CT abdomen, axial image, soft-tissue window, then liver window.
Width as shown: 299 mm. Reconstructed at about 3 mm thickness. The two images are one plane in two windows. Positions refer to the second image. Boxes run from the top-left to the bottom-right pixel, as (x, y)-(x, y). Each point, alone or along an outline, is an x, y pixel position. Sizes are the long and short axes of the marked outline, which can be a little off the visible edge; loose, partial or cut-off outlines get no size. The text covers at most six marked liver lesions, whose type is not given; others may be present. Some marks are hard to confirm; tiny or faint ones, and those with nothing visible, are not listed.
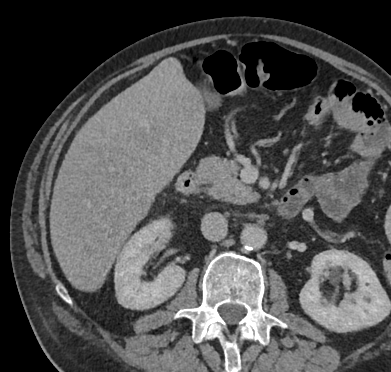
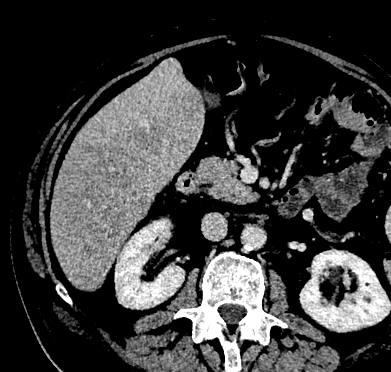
A mildly hypoattenuating focal lesion is seen in the liver. It is hypoattenuating to the liver parenchyma by about 15 HU (50 versus 65 HU). It lies at (146, 138).